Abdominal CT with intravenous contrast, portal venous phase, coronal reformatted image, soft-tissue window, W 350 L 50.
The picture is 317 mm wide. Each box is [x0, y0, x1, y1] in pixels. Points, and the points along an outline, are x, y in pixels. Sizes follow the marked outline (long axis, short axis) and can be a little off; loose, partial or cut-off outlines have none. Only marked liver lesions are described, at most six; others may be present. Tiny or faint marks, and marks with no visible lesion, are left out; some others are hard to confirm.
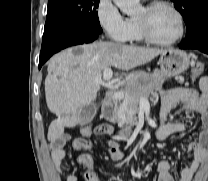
At least five marked liver lesions are seen on this plane. (1) 25 x 19 mm hypoattenuating lesion mainly in the left lobe, within [107, 42, 122, 53]. (2) 20 x 15 mm oval poorly enhancing, hypoattenuating lesion in the liver, abutting the liver capsule, within [71, 46, 83, 55]. (3) 14 x 10 mm ovoid hypoattenuating lesion in the right liver lobe, within [71, 64, 79, 69]. (4) Hypoattenuating focal lesion in the right liver lobe, at (69, 114). (5) Hypoattenuating focal lesion, in the right liver lobe, at (58, 77). Only its margin lies in this plane. Lesion 1 is hypoattenuating to the liver parenchyma by about 25 HU (70 versus 95 HU).